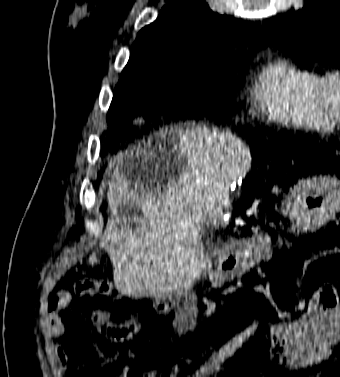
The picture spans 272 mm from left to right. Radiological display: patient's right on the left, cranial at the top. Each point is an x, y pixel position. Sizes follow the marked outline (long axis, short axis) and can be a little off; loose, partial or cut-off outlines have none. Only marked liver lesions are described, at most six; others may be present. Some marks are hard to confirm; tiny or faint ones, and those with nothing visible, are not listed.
CT of the liver, coronal reformatted image, narrow liver window (level 40, width 180 HU).
On this image: One marked liver lesion appears as two separate parts on this plane. (1a) Oval hypoattenuating part, 61 by 46 mm, in the liver, subcapsular, at (153, 165). (1b) Hypoattenuating part, 27 by 21 mm, in the right liver lobe, at (129, 214). Part 1a measures about 10 HU against about 55 HU in the liver around it.